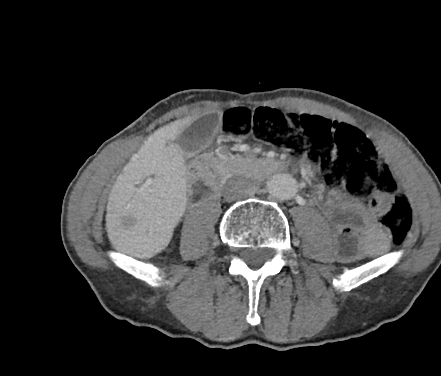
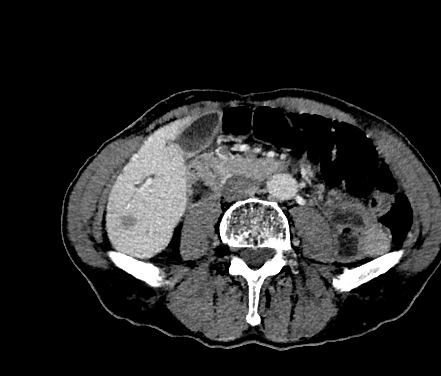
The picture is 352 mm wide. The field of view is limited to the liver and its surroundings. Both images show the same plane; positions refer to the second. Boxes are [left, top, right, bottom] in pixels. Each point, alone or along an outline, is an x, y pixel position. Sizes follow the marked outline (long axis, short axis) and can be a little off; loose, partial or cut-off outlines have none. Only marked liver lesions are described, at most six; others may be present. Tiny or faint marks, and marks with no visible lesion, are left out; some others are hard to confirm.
CT of the upper abdomen with intravenous contrast, portal venous phase, transverse slice, shown in an abdominal window and a narrow liver window.
FINDINGS: A rounded hypoattenuating lesion is seen in the right lobe; it measures about 12 by 12 mm on this slice. It measures about 70 HU against about 105 HU in the liver around it. Its outline runs through 125,215 131,215 135,219 135,223 129,228 125,228 121,224 121,217.
Summary: Rounded hypoattenuating lesion in the right lobe, up to 1.2 cm here.